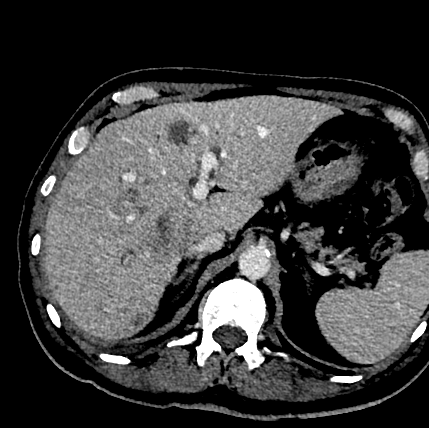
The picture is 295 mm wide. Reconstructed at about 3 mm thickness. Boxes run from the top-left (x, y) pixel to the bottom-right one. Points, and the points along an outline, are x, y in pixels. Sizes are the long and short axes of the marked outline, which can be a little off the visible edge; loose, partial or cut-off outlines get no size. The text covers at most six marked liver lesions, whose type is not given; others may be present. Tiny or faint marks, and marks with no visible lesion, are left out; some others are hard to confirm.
Portal venous CT of the liver, transverse slice, liver window.
Four focal liver lesions are marked on this slice. (1) Slightly hypoattenuating lesion in the liver, at (172, 234). (2) 21 by 19 mm round hypoattenuating, poorly enhancing focal lesion in the liver, within (168, 119) to (196, 145). (3) Hypoattenuating lesion, in the right liver lobe, at (132, 194). It is larger on the slices below. (4) 5 mm hypoattenuating lesion in the right lobe, toward the back, within (136, 318) to (141, 324). Lesion 4 is too small to characterize. Lesion 1 is hypoattenuating to the liver parenchyma by about 15 HU (75 versus 90 HU).